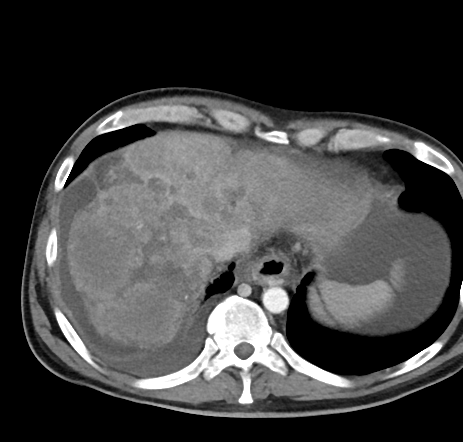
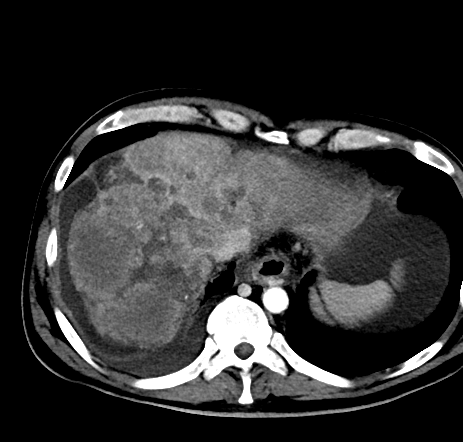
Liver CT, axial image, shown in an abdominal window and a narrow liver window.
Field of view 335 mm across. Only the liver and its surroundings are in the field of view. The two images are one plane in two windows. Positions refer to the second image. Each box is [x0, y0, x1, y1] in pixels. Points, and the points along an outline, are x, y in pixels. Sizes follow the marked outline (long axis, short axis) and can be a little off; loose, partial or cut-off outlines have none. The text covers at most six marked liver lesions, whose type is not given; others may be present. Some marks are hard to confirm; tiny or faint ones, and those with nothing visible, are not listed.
- Findings: This slice shows three marked areas, which belong to two liver lesions. (1a) Large faintly hypoattenuating part, in the liver, at (104, 242). (1b) Hypoattenuating part, 22 x 15 mm, in the liver, within [145, 178, 174, 201]. (2) Hypoattenuating lesion, 4 mm, in the liver, within [187, 173, 192, 178]. At this size, lesion 2 is too small to characterize.
- Appearance: Part 1a's attenuation is about 50 HU; the adjacent liver is about 65 HU. It could be a cluster of lesions or two adjacent lesions that have merged.
- Impression: Multiple liver lesions in both lobes. All are hypoattenuating to the liver.